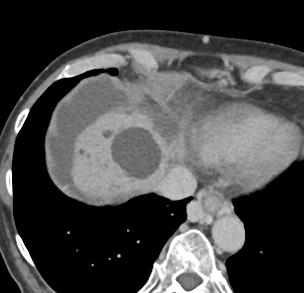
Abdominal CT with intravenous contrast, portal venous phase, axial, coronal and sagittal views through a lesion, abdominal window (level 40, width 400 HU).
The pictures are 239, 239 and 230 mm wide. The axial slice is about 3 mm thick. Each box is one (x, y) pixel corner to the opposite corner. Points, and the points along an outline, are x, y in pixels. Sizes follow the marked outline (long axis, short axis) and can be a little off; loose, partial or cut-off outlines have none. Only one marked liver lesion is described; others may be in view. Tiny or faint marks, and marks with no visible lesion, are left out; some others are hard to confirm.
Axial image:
Round hypoattenuating focal lesion in the liver, about 4.1 x 3.5 cm. It measures about 10 HU against about 95 HU in the liver around it. It is well circumscribed. Outline: 131,128 139,128 146,130 151,135 159,149 160,157 157,167 145,177 136,177 130,175 113,157 112,146 115,137 120,132.
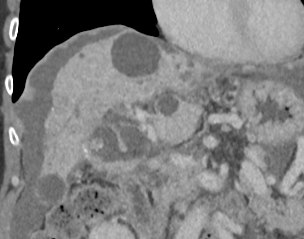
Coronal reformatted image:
4.0 x 3.4 cm. Its edge follows 125,33 139,34 140,36 144,36 151,39 155,43 159,53 159,60 157,67 153,72 146,75 141,75 140,77 130,77 129,75 120,72 116,67 112,56 113,43 116,38.
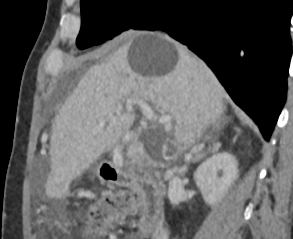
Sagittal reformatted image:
3.9 x 3.5 cm. Outline: 141,34 155,34 156,36 164,38 172,43 177,52 177,59 173,68 169,72 161,75 155,75 154,77 146,77 145,75 136,72 131,67 128,58 129,48 133,39 137,36 140,36.
IMPRESSION: The lesion spans 38 mm transverse, 39 mm anteroposterior and 35 mm craniocaudal, volume about 27 mL.